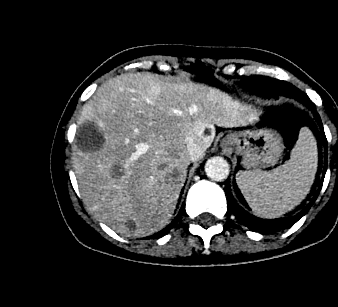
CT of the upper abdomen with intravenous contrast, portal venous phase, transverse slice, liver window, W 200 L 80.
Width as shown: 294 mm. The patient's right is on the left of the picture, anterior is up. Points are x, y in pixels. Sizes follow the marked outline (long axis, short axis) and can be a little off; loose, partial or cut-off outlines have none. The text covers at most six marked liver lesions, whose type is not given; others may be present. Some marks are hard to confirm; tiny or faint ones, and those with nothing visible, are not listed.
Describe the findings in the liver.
There are six marked areas on this slice; they are parts of five liver lesions. (1) 29 by 27 mm hypoattenuating, poorly enhancing focal lesion in the right hepatic lobe, at (89, 137). (2a) Hypoattenuating part, in the liver, at (173, 177). (3) Poorly enhancing, hypoattenuating lesion, 14 by 12 mm, in the right lobe, at (117, 171). (2b) Hypoattenuating part, in the liver, at (174, 153). (4) Rounded hypoattenuating focal lesion, 10 by 9 mm, in the right liver lobe, posteriorly, at (131, 225). (5) Hypoattenuating lesion, 8 mm, in the liver, at (207, 131). At this size, lesion 5 is too small to characterize.
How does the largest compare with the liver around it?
Lesion 1 is hypoattenuating to the liver parenchyma by about 55 HU (35 versus 90 HU).